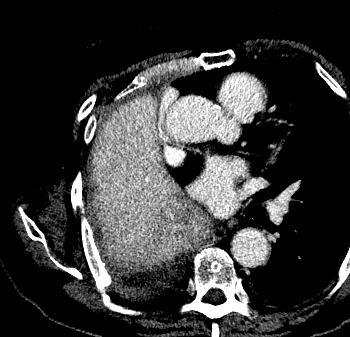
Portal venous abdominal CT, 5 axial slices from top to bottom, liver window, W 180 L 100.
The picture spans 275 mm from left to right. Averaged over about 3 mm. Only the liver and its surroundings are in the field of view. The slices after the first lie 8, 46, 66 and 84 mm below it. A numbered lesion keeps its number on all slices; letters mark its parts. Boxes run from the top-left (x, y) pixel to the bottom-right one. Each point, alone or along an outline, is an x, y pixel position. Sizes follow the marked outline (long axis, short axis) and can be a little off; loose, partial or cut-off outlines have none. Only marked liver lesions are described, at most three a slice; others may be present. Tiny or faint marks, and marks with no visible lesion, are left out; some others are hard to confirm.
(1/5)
(1) This slice shows a hypoattenuating lesion in the liver. It is hypoattenuating to the liver parenchyma by about 25 HU (85 versus 110 HU). It lies at (186, 203).
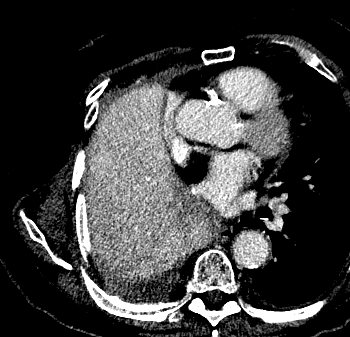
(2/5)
(1) This slice shows a lobulated hypoattenuating mass lesion in the liver. Its attenuation is about 80 HU; the adjacent liver is about 110 HU. Its outline is notched, as when neighboring lesions touch. Position: (190, 203).
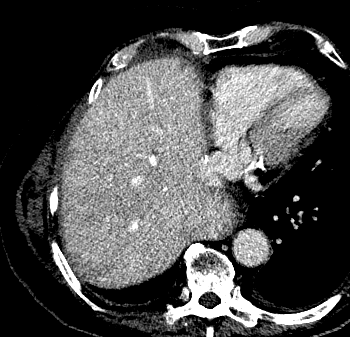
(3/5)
(2) A hypoattenuating lesion is seen in the liver. It lies at (182, 65).
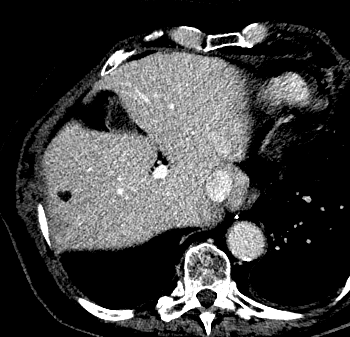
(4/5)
(3) Hypoattenuating focal lesion in the liver, about 11 by 9 mm. It measures about 10 HU against about 115 HU in the liver around it. Its margin is well defined. Location on the image: (57, 191) to (70, 201).
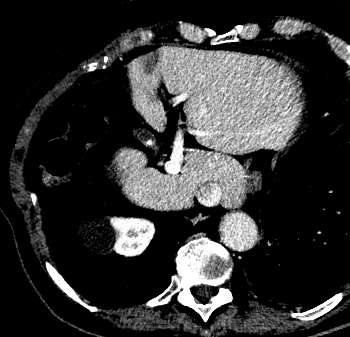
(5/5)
(4) Hypoattenuating lesion in the liver, abutting the liver capsule, about 20 by 15 mm. It measures about 70 HU against about 125 HU in the liver around it. Location on the image: (140, 51) to (159, 73).
IMPRESSION: Four marked liver lesions are seen on these slices.